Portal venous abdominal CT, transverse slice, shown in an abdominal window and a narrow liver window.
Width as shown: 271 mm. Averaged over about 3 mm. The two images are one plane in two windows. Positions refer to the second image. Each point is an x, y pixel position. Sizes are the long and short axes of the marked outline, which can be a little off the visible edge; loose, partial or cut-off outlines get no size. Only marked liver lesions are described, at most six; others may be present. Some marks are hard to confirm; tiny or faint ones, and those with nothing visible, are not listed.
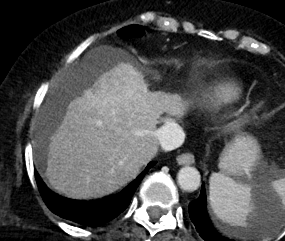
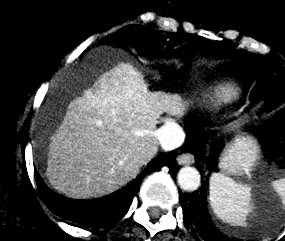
Description: This slice shows a large faintly hyperattenuating mass lesion in the liver. It measures about 100 HU against about 90 HU in the liver around it. It lies at (116, 89).
Conclusion: Large faintly hyperattenuating mass lesion in the liver on this slice.